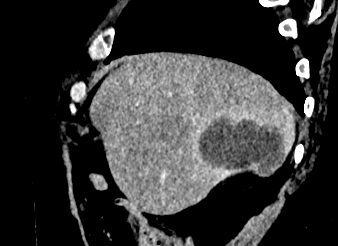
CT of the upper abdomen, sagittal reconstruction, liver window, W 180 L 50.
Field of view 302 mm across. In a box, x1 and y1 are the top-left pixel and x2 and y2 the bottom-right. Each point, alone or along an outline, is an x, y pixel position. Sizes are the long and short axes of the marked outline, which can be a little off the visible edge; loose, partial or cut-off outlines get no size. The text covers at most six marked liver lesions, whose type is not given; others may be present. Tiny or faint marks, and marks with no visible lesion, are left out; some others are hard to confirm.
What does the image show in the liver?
There is an ovoid hypoattenuating lesion in the right liver lobe, subcapsular, measuring about 7.6 x 4.6 cm.
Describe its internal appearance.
It is hypoattenuating to the liver parenchyma by about 55 HU (25 versus 80 HU).
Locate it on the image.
It lies within x1=200 y1=116 x2=283 y2=173.